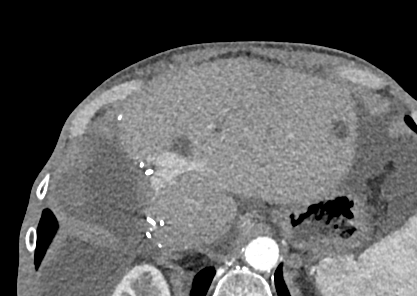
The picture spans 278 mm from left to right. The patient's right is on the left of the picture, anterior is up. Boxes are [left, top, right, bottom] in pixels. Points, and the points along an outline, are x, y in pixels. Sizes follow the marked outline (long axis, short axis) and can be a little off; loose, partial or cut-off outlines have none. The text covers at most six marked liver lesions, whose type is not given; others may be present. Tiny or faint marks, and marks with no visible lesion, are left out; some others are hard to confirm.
CT of the liver, axial image, soft-tissue window.
- Findings: This slice shows two marked liver lesions. (1) 14 by 13 mm round hypoattenuating focal lesion in the liver, outline 181,136 186,137 190,142 190,152 186,155 181,155 172,149 173,141. (2) 14 by 11 mm hypoattenuating lesion in the liver, outline 334,121 341,121 346,124 348,134 345,138 339,139 332,133 331,126.
- Appearance: Lesion 1 measures about 10 HU against about 75 HU in the liver around it. It is well circumscribed.
- Impression: Two liver lesions, the largest 1.4 cm on this slice.